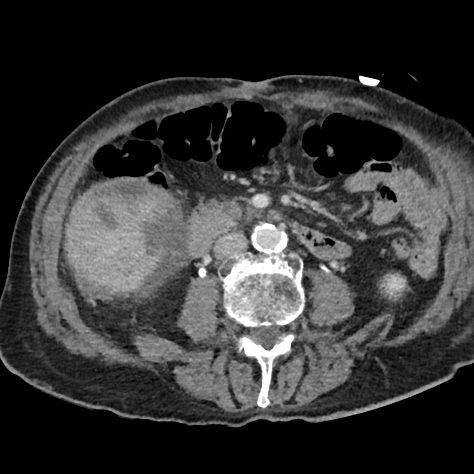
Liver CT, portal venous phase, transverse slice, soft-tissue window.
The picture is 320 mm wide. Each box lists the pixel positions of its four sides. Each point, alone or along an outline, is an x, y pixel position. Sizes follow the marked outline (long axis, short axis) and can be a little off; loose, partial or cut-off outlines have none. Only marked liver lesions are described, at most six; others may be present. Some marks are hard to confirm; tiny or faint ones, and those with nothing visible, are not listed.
- Findings: A rounded mass is seen in the right liver lobe, abutting the liver capsule; it measures about 82 by 73 mm on this slice.
- Appearance: It enhances only in part, measuring from about 25 to 110 HU.
- Position: Its outline runs through (121, 180) (144, 181) (155, 186) (163, 192) (171, 202) (176, 214) (177, 236) (169, 260) (155, 276) (127, 291) (107, 293) (89, 287) (83, 283) (72, 270) (66, 253) (68, 223) (74, 208) (83, 197) (100, 187).
- Impression: Rounded mass, 8.2 cm, in the right liver lobe.